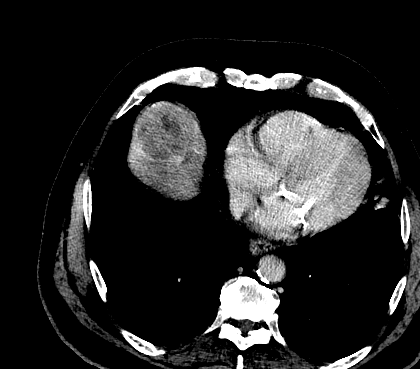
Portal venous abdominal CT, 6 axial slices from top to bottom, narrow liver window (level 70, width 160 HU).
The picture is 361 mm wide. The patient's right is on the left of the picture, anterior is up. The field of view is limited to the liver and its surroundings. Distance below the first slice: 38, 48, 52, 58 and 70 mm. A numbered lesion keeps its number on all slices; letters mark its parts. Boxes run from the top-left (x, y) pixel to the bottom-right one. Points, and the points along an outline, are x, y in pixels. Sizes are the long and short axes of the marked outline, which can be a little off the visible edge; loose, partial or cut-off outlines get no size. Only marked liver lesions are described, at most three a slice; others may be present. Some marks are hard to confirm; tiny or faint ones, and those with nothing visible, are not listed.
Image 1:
(1) This slice shows a lesion with heterogeneous enhancement in the liver, about 54 x 46 mm. It lies within (138, 107) to (195, 159).
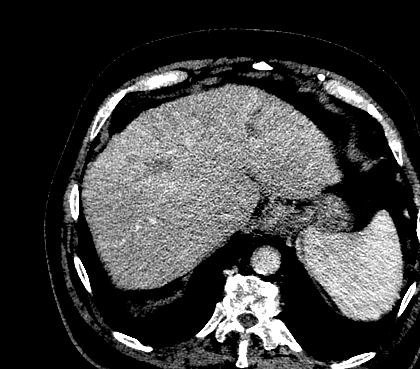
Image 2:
(2) There is a mildly hypoattenuating lesion in the left hepatic lobe. It is larger on the slices below. Its attenuation is about 80 HU; the adjacent liver is about 90 HU. It lies at (259, 119).
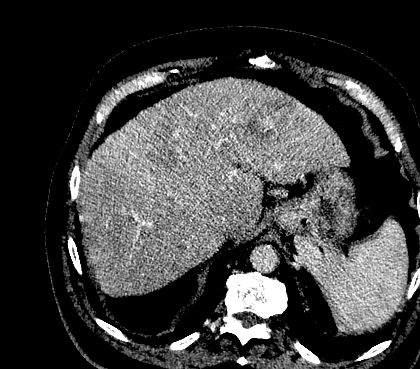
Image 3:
This slice shows at least two marked liver lesions. (2) Faintly hypoattenuating mass in the left hepatic lobe, at (262, 123). (3) Hypoattenuating lesion in the liver, at (166, 125). Lesion 2 is hypoattenuating to the liver parenchyma by about 15 HU (75 versus 90 HU).
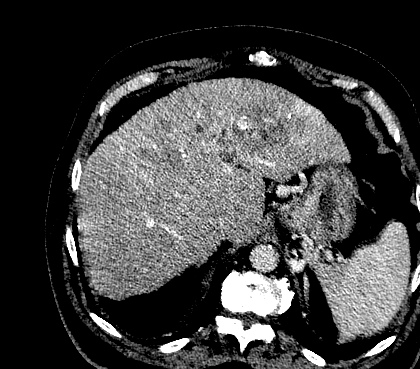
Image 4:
At least three marked liver lesions are seen on this slice. (2) Mildly hypoattenuating mass, 53 x 45 mm, in the left hepatic lobe, within (233, 99) to (293, 153). (3) Hypoattenuating lesion in the liver, at (165, 125). (4) 6 mm hypoattenuating lesion in the left liver lobe, within (196, 125) to (202, 132). Lesion 4 is too small to characterize. Lesion 2's attenuation is about 70 HU; the adjacent liver is about 85 HU.
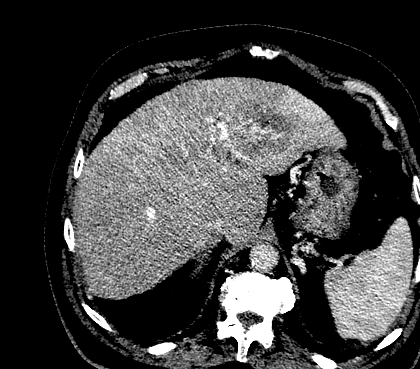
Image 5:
(2) This slice shows a faintly hypoattenuating lesion in the left lobe. Its attenuation is about 75 HU; the adjacent liver is about 90 HU. Position: (259, 129).
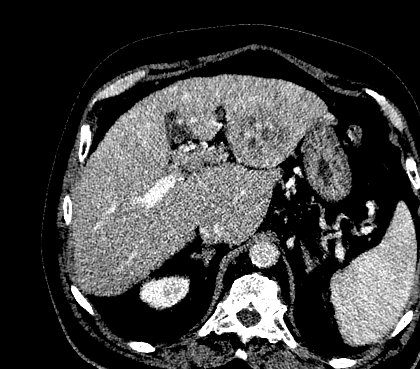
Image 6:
(2) There is a slightly hypoattenuating lesion in the left liver lobe, measuring about 50 x 44 mm. It measures about 70 HU against about 85 HU in the liver around it. Position: (235, 103) to (290, 156).
IMPRESSION: Four marked liver lesions are seen on these slices.